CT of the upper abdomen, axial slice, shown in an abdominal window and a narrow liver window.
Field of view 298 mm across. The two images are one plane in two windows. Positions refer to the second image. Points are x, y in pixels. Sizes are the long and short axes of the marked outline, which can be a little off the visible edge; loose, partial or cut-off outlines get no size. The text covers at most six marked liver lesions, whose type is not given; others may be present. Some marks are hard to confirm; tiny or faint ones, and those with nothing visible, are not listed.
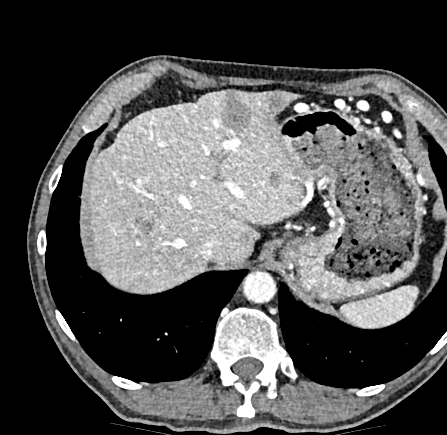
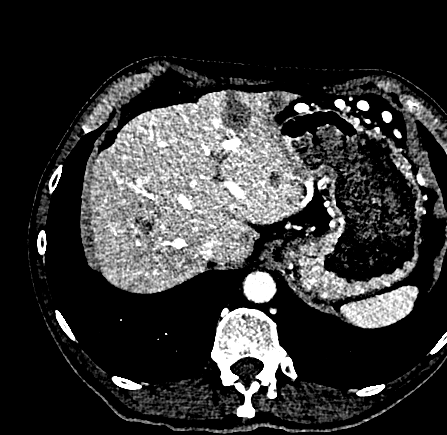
Findings: Four marked liver lesions are seen on this slice. (1) 26 x 20 mm hypoattenuating lesion in the left hepatic lobe, at (236, 114). (2) Hypoattenuating lesion, in the right hepatic lobe, at (146, 224). This slice passes near its lower end. (3) Hypoattenuating lesion, 9 mm, in the left liver lobe, at (276, 102). (4) 7 mm hypoattenuating focal lesion in the left lobe, at (274, 177). At this size, lesions 3 and 4 are too small to characterize. Lesion 1's attenuation is about 85 HU; the adjacent liver is about 140 HU.
Summary: Multiple liver lesions in both lobes, up to 2.6 cm here. All are hypoattenuating to the liver.